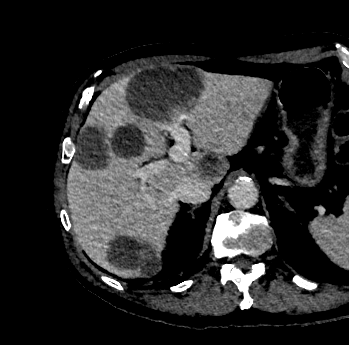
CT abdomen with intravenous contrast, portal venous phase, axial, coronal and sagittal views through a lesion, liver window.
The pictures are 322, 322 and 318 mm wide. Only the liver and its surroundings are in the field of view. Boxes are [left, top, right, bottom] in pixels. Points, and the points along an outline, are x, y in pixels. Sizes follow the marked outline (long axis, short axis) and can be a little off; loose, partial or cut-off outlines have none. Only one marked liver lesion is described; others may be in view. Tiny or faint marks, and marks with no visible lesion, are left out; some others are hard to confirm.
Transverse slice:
A hypoattenuating, poorly enhancing lesion is seen in the liver; it measures about 74 x 55 mm on this slice. It is hypoattenuating to the liver parenchyma by about 65 HU (40 versus 105 HU). Outline: 155,63 161,63 166,66 191,67 198,71 201,74 203,79 203,88 196,104 190,110 178,113 168,121 158,121 140,117 132,112 126,100 126,88 130,79 136,73 139,72 146,66.
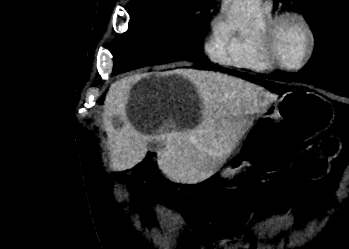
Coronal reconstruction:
74 x 71 mm. Its edge follows 174,73 182,75 188,79 197,89 202,101 201,120 193,128 182,131 173,130 160,135 158,139 162,142 163,145 157,149 152,149 148,145 150,137 138,131 127,118 126,104 130,90 137,81 148,75 169,75.
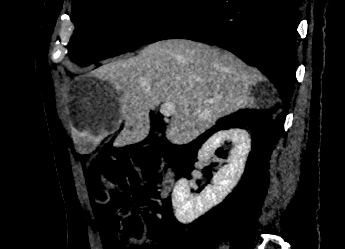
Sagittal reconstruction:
70 x 54 mm. Its outline runs through 83,75 93,75 108,81 121,93 121,116 116,128 108,133 93,136 91,138 93,145 88,150 85,150 78,145 77,139 80,134 69,122 63,107 63,103 67,95 67,89 70,83 74,79.
IMPRESSION: The lesion spans 89 mm transverse, 56 mm anteroposterior and 71 mm craniocaudal, volume about 120 mL.